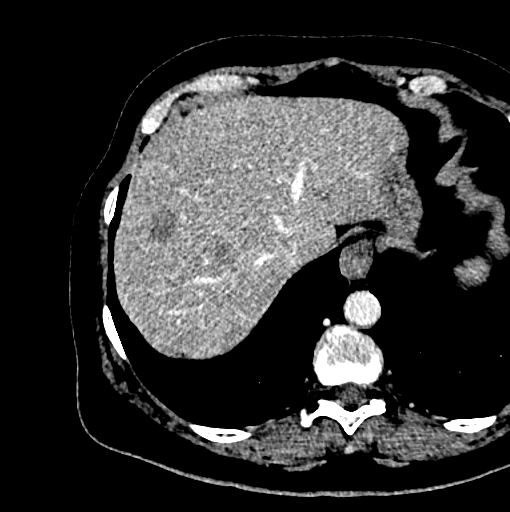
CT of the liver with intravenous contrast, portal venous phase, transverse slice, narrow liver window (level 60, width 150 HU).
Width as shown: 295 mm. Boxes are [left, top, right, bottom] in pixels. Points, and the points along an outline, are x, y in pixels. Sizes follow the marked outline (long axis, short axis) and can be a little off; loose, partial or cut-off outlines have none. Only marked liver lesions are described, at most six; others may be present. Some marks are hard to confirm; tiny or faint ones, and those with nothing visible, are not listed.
FINDINGS: This slice shows at least two marked liver lesions. (1) 2.1 x 1.8 cm hypoattenuating focal lesion in the right liver lobe, within [146, 209, 178, 241]. (2) Round hypoattenuating lesion, 1.3 x 1.1 cm, in the right hepatic lobe, within [213, 243, 232, 262]. Lesion 1 measures about 55 HU against about 80 HU in the liver around it.
Summary: Multiple liver lesions in the right lobe, up to 2.1 cm here.